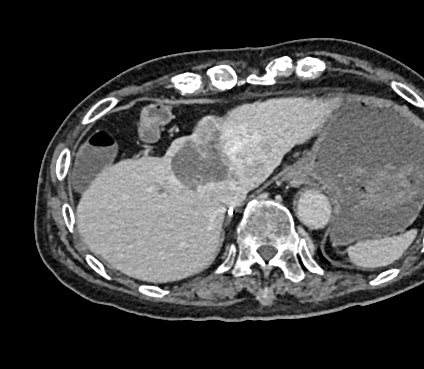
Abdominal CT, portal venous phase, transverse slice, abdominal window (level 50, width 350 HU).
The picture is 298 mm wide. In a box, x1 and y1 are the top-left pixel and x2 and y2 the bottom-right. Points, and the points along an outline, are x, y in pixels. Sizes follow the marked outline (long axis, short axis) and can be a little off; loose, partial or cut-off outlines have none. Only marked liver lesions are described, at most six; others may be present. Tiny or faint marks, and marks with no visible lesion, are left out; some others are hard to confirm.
On this image: There is a large heterogeneously enhancing lesion in the liver. It enhances only in part, measuring from about 30 to 160 HU. Location on the image: (223, 156).
Conclusion: Large heterogeneously enhancing lesion in the liver.